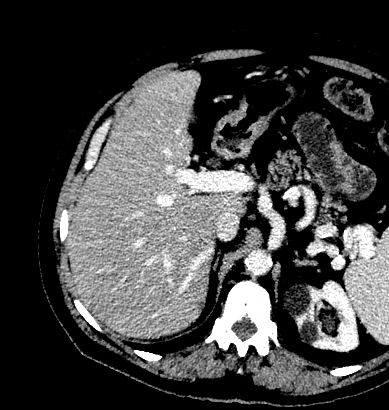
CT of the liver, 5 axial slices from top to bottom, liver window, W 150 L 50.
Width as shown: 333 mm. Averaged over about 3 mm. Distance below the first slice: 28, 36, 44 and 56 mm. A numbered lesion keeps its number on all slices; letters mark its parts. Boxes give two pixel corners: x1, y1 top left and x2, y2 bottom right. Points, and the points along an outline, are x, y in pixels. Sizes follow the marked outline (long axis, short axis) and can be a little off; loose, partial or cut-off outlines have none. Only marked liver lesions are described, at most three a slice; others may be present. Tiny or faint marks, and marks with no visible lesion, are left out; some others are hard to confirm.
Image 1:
No liver lesion is outlined on this slice. The liver measures about 70 HU.
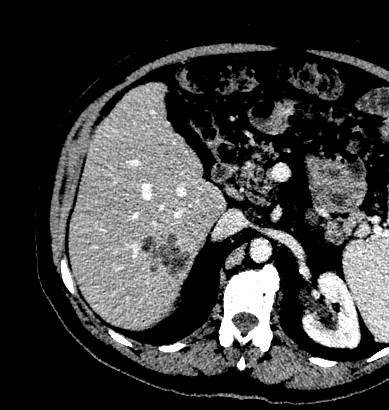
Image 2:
(1) Lobulated hypoattenuating lesion in the right liver lobe, about 43 by 36 mm overall. Its attenuation is about 35 HU; the adjacent liver is about 70 HU. Its outline is notched, as when neighboring lesions touch. Its bounding box is x1=142 y1=234 x2=189 y2=276.
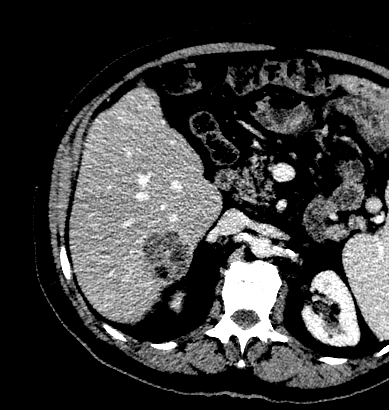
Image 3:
(1) There is a round hypoattenuating lesion in the right hepatic lobe, measuring about 44 by 40 mm. Its attenuation is about 35 HU; the adjacent liver is about 70 HU. It is heterogeneous, ranging from about -5 to 60 HU. Its bounding box is x1=143 y1=232 x2=189 y2=279.
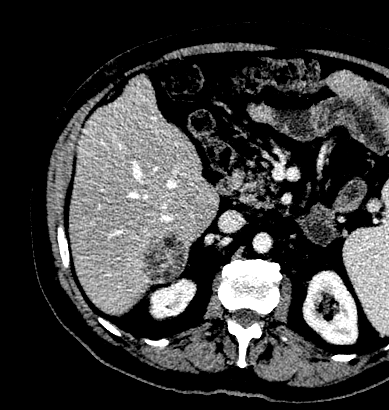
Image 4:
(1) This slice shows a hypoattenuating mass lesion in the right lobe, abutting the liver capsule, about 43 by 36 mm. It measures about 35 HU against about 70 HU in the liver around it. It lies within x1=144 y1=234 x2=185 y2=280.
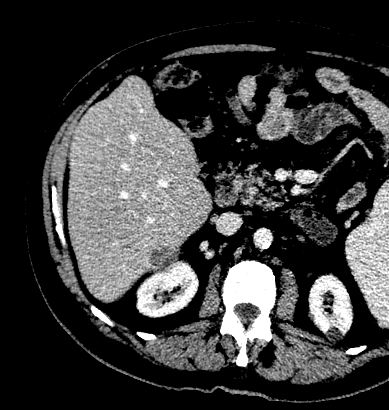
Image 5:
(1) This slice shows a hypoattenuating focal lesion in the right hepatic lobe. This slice passes near its lower end. It is hypoattenuating to the liver parenchyma by about 35 HU (40 versus 75 HU). Location on the image: (162, 258).
IMPRESSION: One marked liver lesion is seen on these slices in the right lobe. It spans 41 mm transverse, 42 mm anteroposterior and 40 mm craniocaudal, volume about 33 mL.